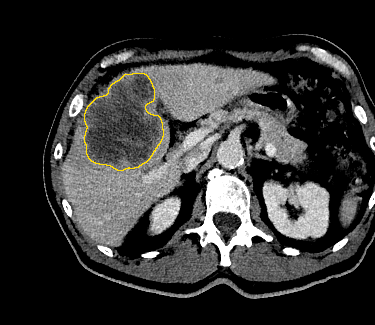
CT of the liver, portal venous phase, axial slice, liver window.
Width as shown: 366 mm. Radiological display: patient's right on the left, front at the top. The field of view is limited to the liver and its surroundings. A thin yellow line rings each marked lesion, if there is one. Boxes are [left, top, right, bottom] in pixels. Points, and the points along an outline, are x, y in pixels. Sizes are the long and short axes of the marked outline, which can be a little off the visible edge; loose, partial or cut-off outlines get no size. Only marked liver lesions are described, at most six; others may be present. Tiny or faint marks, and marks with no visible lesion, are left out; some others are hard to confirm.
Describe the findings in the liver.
This slice shows a poorly enhancing, hypoattenuating mass lesion mostly in the right hepatic lobe, about 98 x 77 mm.
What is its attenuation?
Its attenuation is about 40 HU; the adjacent liver is about 85 HU.